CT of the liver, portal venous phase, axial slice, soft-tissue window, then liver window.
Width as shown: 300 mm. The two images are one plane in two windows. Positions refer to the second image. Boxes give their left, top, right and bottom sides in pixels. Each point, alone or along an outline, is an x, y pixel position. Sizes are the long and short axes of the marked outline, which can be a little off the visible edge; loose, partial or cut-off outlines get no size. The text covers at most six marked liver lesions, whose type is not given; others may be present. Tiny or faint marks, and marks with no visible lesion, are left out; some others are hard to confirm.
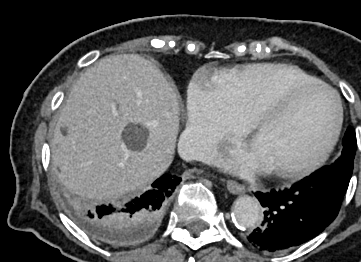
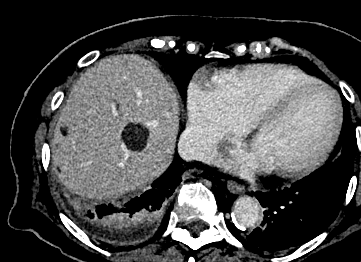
Three focal liver lesions are marked on this slice. (1) Round hypoattenuating lesion, 24 by 22 mm, in the liver, outline (130, 123) (140, 124) (145, 127) (147, 130) (147, 137) (145, 144) (140, 150) (132, 150) (128, 148) (123, 139) (122, 133) (125, 127). (2) 8 by 6 mm hypoattenuating lesion in the right hepatic lobe, outline (62, 127) (66, 127) (67, 129) (66, 135) (63, 135) (61, 133) (60, 129). (3) 4 mm hypoattenuating lesion in the right hepatic lobe, within left=57, top=167, right=60, bottom=171. Lesions 2 and 3 are too small to characterize. Lesion 1's attenuation is about 15 HU; the adjacent liver is about 95 HU. It is well defined.